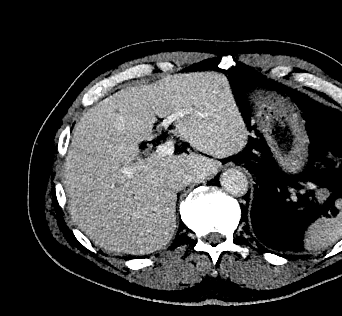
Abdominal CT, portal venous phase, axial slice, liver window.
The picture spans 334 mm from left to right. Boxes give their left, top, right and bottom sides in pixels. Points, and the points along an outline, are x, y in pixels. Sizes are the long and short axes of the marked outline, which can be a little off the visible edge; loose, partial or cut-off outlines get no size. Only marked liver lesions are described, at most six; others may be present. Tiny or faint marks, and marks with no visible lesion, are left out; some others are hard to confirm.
A hypoattenuating focal lesion is seen in the right lobe; it measures about 3 mm on this slice. It is too small to characterize. Position: left=116, top=184, right=118, bottom=186.